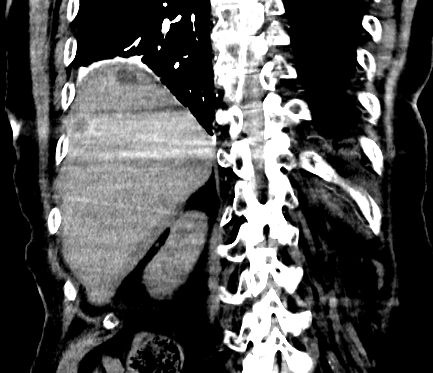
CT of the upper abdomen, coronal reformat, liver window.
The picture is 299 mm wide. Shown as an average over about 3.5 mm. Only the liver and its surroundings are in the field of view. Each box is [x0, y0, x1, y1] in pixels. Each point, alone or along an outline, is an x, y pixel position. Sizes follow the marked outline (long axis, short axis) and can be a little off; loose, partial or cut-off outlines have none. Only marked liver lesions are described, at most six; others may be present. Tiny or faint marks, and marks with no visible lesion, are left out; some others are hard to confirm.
A round hypoattenuating lesion is seen in the right hepatic lobe; it measures about 16 x 13 mm on this plane. Its attenuation is about 15 HU; the adjacent liver is about 60 HU. Outline: 122,67 134,69 137,77 135,83 120,83 117,77 117,71.